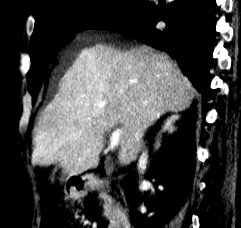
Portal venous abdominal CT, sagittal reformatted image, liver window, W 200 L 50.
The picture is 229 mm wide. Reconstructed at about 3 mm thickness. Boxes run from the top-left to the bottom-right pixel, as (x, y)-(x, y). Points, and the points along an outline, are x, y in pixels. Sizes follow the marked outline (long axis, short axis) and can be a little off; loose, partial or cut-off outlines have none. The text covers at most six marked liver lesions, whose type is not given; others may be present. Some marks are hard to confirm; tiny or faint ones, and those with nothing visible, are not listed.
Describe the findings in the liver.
This plane shows a large lobulated slightly hyperattenuating lesion mainly in the left lobe.
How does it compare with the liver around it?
Its attenuation is about 100 HU; the adjacent liver is about 85 HU. It may consist of adjoining lesions.
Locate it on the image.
It lies at (78, 103).